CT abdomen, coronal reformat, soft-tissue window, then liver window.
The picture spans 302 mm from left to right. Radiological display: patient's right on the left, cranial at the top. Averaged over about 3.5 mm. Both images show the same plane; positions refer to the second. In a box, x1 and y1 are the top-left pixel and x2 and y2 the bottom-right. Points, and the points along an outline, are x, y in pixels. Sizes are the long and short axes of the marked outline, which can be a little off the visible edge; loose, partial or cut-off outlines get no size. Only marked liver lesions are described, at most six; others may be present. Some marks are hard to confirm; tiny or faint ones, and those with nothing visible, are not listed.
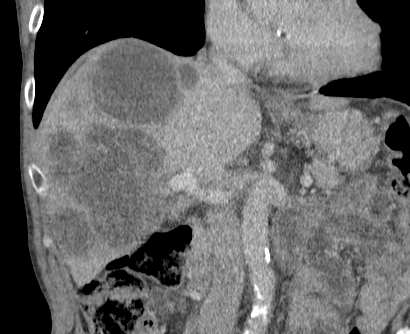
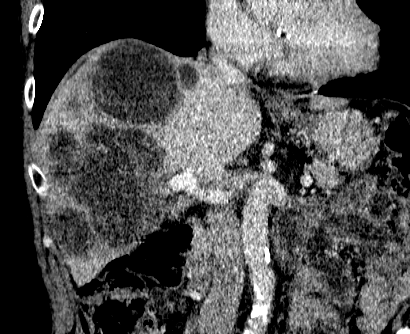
One marked liver lesion appears as two separate parts on this plane. (1a) Large hypoattenuating part, in the right liver lobe, subcapsular, at (116, 174). (1b) Hypoattenuating part in the right liver lobe, at (74, 104). Part 1a's attenuation is about 30 HU; the adjacent liver is about 80 HU. It could be a cluster of lesions or two adjacent lesions that have merged.